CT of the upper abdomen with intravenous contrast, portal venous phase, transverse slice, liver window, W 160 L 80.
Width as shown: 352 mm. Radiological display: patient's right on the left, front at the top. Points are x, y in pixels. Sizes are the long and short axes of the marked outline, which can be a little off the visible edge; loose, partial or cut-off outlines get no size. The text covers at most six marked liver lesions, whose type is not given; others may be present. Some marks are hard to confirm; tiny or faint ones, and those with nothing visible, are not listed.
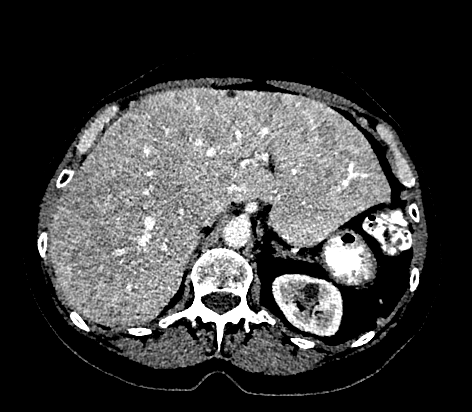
Description: This slice shows at least two marked liver lesions. (1) Faintly hypoattenuating focal lesion, 1.4 x 1.2 cm, in the left liver lobe, at (327, 129). (2) 0.4 cm hypoattenuating focal lesion in the left lobe, at (230, 94). At this size, lesion 2 is too small to characterize. Lesion 1's attenuation is about 90 HU; the adjacent liver is about 105 HU.
Impression: Multiple liver lesions in the left lobe, up to 1.4 cm here.